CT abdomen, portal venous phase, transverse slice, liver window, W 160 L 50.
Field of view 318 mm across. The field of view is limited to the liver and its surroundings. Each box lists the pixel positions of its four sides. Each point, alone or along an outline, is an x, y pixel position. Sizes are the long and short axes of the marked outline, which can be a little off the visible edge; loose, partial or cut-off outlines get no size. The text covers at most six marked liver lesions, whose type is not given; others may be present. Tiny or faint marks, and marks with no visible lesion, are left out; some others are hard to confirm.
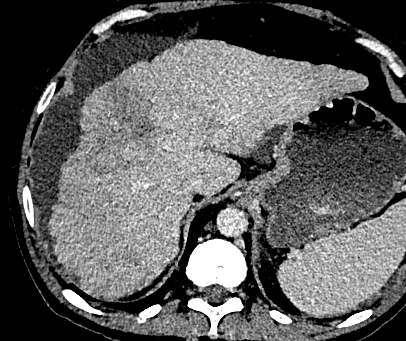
Findings: Large slightly hypoattenuating lesion in the liver. It measures about 55 HU against about 70 HU in the liver around it. It lies at (122, 115).
IMPRESSION: Large slightly hypoattenuating lesion in the liver on this slice.